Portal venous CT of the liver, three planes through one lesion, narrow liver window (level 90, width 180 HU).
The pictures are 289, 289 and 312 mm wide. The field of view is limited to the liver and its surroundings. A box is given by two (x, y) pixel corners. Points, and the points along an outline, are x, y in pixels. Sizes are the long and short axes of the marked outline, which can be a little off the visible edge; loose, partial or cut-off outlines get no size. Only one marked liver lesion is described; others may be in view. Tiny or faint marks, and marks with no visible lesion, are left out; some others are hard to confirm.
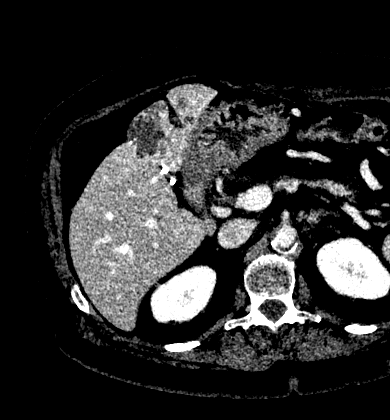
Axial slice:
Round hypoattenuating, poorly enhancing mass mainly in the right lobe, abutting the liver capsule, about 31 x 27 mm. It measures about 50 HU against about 115 HU in the liver around it. Its outline runs through (139, 116) (147, 116) (152, 118) (157, 121) (164, 130) (164, 136) (158, 148) (152, 154) (145, 154) (143, 156) (139, 156) (137, 154) (137, 147) (129, 136) (130, 125) (132, 121).
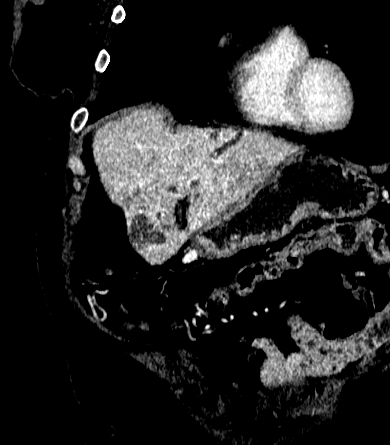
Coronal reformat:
30 x 25 mm. Its outline runs through (138, 214) (144, 214) (145, 216) (151, 217) (162, 226) (165, 236) (164, 242) (151, 244) (150, 246) (143, 248) (138, 248) (131, 242) (129, 236) (130, 224) (132, 218) (137, 216).
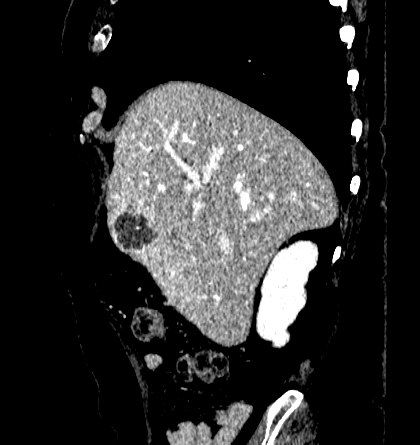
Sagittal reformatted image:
32 x 27 mm. Its edge follows (125, 213) (132, 214) (133, 216) (144, 217) (149, 227) (156, 233) (156, 236) (149, 243) (143, 244) (139, 248) (122, 247) (117, 240) (115, 225) (117, 218).
Summary: The lesion is 2.7 x 3.1 x 2.7 cm in extent (transverse x anteroposterior x craniocaudal), about 10 mL.